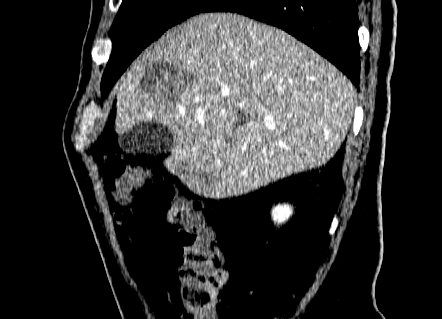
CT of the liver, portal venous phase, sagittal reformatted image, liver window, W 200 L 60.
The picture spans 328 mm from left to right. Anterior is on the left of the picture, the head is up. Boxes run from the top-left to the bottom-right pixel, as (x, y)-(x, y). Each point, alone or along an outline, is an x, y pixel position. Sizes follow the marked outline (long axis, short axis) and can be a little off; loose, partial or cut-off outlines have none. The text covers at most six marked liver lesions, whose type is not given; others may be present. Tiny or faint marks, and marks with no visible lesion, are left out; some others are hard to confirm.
Description: Three marked liver lesions are seen on this plane. (1) Round hypoattenuating, poorly enhancing lesion, 40 x 34 mm, in the right liver lobe, within (140, 59)-(193, 104). (2) Hypoattenuating lesion in the right liver lobe, at (203, 174). This plane passes near its edge. (3) Hypoattenuating focal lesion, in the right lobe, at (241, 118). This plane passes near its edge. Lesion 1 measures about 50 HU against about 85 HU in the liver around it.
IMPRESSION: Multiple liver lesions in the right lobe, up to 4.0 cm here. All are hypoattenuating to the liver.